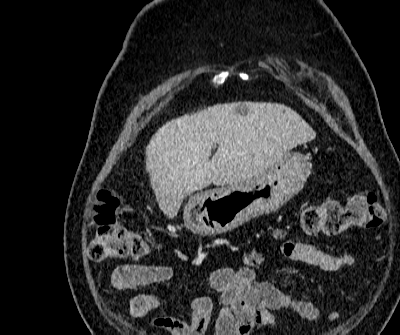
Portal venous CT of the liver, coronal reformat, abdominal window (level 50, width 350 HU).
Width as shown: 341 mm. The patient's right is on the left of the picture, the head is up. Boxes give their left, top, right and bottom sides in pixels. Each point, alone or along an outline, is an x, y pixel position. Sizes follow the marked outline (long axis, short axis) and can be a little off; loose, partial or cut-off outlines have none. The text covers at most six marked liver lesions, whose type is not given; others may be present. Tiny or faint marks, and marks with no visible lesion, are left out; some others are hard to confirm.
Description: There is a round hypoattenuating lesion in the left hepatic lobe, measuring about 1.2 x 1.0 cm. It is hypoattenuating to the liver parenchyma by about 65 HU (40 versus 105 HU). It is well defined. Its outline runs through (241, 103) (242, 105) (245, 105) (247, 107) (247, 112) (245, 115) (239, 115) (235, 112) (235, 107) (240, 105).
Impression: Round hypoattenuating lesion in the left hepatic lobe, 1.2 cm on this plane.